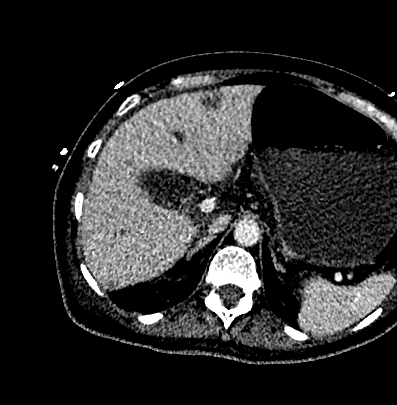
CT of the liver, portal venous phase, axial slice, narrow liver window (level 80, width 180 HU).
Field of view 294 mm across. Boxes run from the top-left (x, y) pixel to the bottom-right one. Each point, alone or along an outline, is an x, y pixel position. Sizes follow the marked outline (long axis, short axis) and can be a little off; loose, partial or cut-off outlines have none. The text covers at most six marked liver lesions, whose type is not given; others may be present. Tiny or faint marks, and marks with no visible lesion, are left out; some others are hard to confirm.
A hypoattenuating, poorly enhancing lesion is seen in the left hepatic lobe; it measures about 1.6 x 1.3 cm on this slice. Its attenuation is about 50 HU; the adjacent liver is about 100 HU. Its outline runs through 214,92 220,94 221,96 220,105 215,109 204,107 201,103 201,99 205,95.